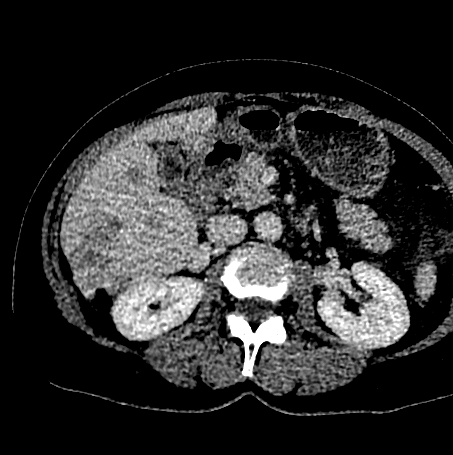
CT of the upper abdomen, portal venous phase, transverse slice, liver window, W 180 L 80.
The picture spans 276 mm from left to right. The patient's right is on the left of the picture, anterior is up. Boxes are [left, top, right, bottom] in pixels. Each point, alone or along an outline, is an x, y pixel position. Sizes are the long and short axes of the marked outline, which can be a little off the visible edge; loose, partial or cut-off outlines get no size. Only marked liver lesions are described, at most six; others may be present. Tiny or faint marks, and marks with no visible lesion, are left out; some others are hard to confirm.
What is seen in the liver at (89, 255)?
Hypoattenuating mass in the right liver lobe. This slice passes near its lower end. It is hypoattenuating to the liver parenchyma by about 25 HU (65 versus 90 HU). Its outline is notched, as when neighboring lesions touch.
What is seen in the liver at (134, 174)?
Hypoattenuating focal lesion in the right hepatic lobe. It is larger on the slices above. Its attenuation is about 65 HU; the adjacent liver is about 95 HU.